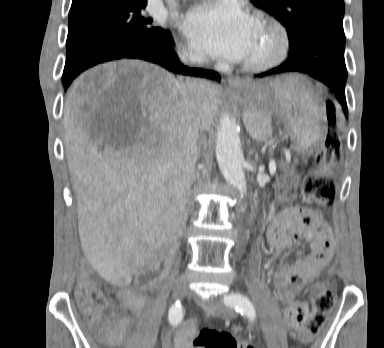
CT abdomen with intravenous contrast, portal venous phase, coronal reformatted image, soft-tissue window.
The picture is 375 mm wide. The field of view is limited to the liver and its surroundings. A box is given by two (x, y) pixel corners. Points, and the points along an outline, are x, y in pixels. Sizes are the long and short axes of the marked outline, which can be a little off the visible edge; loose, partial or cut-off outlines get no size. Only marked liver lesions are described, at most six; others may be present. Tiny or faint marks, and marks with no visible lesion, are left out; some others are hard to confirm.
A large hypoattenuating mass lesion is seen mainly in the right lobe, subcapsular. It measures about 55 HU against about 95 HU in the liver around it. It enhances only in part, measuring from about 20 to 90 HU. Position: (134, 113).